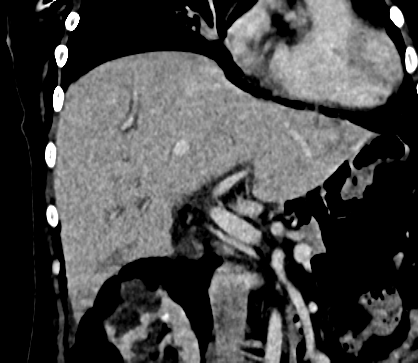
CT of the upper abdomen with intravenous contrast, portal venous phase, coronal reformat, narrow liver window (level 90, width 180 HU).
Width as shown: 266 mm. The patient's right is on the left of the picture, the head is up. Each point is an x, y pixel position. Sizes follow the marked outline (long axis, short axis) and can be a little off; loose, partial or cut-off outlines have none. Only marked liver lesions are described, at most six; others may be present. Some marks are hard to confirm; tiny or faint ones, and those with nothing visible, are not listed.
On this image: This plane shows a hypoattenuating focal lesion in the left lobe, abutting the liver capsule, about 0.6 cm. At this size it is too small to characterize. It lies at (335, 122).
Impression: Hypoattenuating focal lesion, 6 mm, in the left lobe.